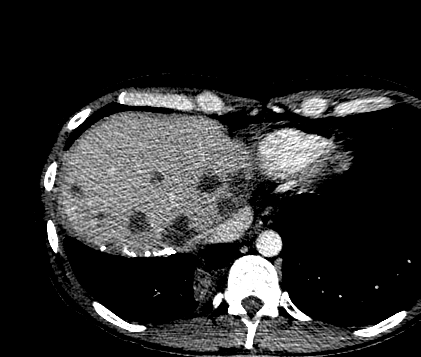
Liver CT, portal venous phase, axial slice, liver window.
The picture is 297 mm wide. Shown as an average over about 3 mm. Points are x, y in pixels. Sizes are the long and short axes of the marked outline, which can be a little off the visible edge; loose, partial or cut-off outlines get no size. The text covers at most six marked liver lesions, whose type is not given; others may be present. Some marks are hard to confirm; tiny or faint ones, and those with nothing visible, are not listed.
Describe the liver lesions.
There are seven marked areas on this slice; they are parts of six liver lesions. (1) 2.5 x 2.1 cm hypoattenuating focal lesion in the liver, at (178, 232). (2a) Lobulated hypoattenuating, poorly enhancing part in the liver, at (227, 205). (3) Hypoattenuating, poorly enhancing focal lesion in the liver, at (138, 223). This slice passes near its upper end. (2b) Hypoattenuating part, 1.9 x 1.5 cm, in the liver, at (209, 183). (4) Hypoattenuating lesion, 0.9 cm, in the liver, at (156, 177). (5) 0.9 cm hypoattenuating focal lesion in the liver, at (76, 190). Lesion 5 is too small to characterize.
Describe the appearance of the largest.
Lesion 1's attenuation is about 30 HU; the adjacent liver is about 80 HU.